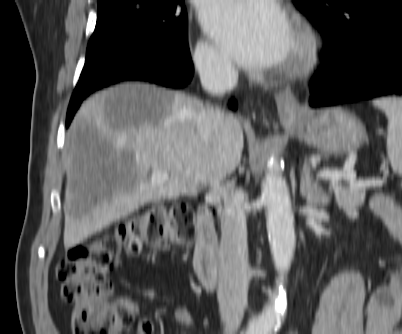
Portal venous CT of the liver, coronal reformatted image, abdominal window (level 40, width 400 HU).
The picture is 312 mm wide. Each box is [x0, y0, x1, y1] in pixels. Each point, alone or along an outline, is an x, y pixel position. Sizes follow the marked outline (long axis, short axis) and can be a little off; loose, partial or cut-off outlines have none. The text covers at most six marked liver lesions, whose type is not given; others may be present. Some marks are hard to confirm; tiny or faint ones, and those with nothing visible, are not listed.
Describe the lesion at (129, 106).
Hypoattenuating mass in the right liver lobe, about 59 by 39 mm. It measures about 25 HU against about 85 HU in the liver around it.
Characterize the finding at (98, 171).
Hypoattenuating mass in the right lobe, about 79 by 59 mm. Its attenuation is about 30 HU; the adjacent liver is about 85 HU.